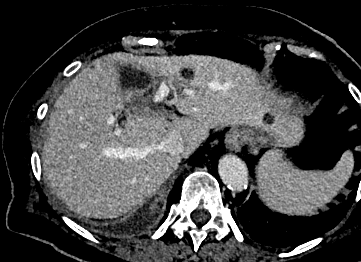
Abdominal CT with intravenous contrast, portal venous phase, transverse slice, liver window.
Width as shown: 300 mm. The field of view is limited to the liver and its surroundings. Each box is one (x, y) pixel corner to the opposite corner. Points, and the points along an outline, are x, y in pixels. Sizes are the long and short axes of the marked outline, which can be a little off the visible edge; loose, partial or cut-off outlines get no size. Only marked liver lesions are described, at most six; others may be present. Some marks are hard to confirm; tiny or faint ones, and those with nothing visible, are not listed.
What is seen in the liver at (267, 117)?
Hypoattenuating lesion in the left lobe, about 0.7 cm. At this size it is too small to characterize.
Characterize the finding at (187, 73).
Round hypoattenuating lesion in the left lobe. It is larger on the slices above. It is hypoattenuating to the liver parenchyma by about 80 HU (15 versus 95 HU). It is well defined.
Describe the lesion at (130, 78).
Ovoid hypoattenuating lesion in the liver, about 2.7 x 1.9 cm. It measures about 15 HU against about 80 HU in the liver around it.